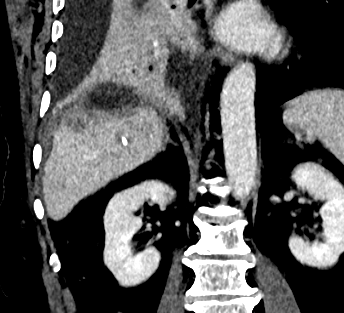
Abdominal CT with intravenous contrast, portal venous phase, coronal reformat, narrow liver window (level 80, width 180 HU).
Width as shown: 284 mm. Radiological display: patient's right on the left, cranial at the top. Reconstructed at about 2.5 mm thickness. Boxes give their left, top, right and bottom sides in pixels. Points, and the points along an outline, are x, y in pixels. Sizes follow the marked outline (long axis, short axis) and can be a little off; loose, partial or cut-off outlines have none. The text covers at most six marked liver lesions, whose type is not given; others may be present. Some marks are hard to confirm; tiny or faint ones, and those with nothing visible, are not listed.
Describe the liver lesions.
Large hypoattenuating lesion in the right lobe.
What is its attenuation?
Its attenuation is about 50 HU; the adjacent liver is about 100 HU. It enhances only in part, measuring from about 15 to 85 HU.
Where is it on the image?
It lies at (106, 99).